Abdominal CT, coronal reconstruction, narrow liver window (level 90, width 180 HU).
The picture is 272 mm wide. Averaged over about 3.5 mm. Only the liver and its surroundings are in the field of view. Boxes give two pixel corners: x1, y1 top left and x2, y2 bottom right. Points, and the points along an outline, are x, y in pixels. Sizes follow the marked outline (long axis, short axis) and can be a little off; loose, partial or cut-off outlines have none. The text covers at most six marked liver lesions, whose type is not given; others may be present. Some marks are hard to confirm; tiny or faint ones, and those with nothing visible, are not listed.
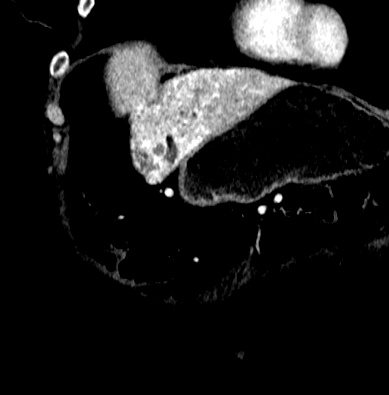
- Findings: A hypoattenuating lesion is seen in the liver.
- Appearance: Its attenuation is about 90 HU; the adjacent liver is about 130 HU.
- Position: (144, 160).
- Impression: Hypoattenuating lesion in the liver.